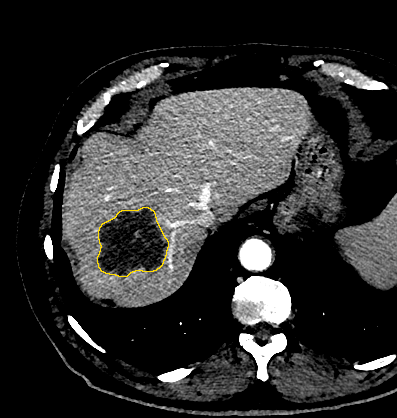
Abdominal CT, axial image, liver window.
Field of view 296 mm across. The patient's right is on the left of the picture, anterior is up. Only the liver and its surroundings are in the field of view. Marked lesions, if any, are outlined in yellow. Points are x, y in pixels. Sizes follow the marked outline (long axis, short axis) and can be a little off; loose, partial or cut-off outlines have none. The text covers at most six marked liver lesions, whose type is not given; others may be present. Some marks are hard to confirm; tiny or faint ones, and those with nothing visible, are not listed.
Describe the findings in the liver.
There is a hypoattenuating lesion in the right hepatic lobe, measuring about 58 by 52 mm.
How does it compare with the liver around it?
It measures about 30 HU against about 95 HU in the liver around it.